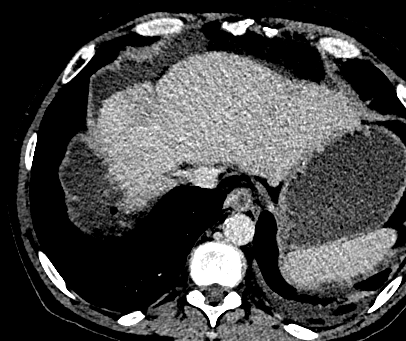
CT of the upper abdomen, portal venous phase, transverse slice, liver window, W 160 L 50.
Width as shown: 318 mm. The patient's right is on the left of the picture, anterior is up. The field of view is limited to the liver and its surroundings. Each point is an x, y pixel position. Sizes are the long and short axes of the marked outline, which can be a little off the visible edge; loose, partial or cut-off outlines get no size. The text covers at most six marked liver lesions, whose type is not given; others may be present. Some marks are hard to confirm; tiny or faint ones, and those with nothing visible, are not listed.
A faintly hypoattenuating focal lesion is seen in the liver. It is larger on the slices below. Its attenuation is about 60 HU; the adjacent liver is about 75 HU. It lies at (144, 106).